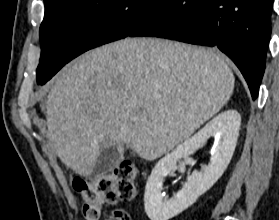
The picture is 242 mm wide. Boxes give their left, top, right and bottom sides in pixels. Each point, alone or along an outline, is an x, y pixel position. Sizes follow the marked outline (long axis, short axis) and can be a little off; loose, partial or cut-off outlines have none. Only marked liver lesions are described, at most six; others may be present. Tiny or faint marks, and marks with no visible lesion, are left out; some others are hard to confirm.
CT of the liver, sagittal reconstruction, soft-tissue window.
FINDINGS: At least two marked liver lesions are seen on this plane. (1) 13 x 12 mm rounded hypoattenuating lesion in the right hepatic lobe, outline (117, 75) (119, 75) (122, 78) (124, 84) (122, 88) (111, 87) (111, 80) (114, 76). (2) Hypoattenuating lesion, in the right hepatic lobe, anteriorly, at (93, 114). Only its margin lies in this plane. Lesion 1's attenuation is about 60 HU; the adjacent liver is about 80 HU.
Summary: Multiple liver lesions in the right lobe.